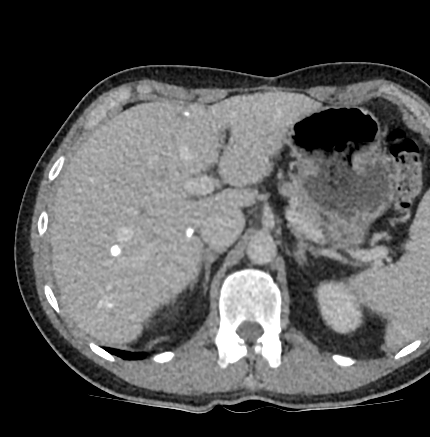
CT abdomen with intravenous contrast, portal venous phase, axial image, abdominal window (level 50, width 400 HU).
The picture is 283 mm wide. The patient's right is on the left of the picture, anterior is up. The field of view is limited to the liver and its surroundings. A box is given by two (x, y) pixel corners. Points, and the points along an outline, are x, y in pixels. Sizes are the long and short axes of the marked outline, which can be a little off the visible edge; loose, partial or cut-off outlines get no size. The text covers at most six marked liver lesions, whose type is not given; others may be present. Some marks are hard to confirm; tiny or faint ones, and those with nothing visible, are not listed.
Findings: Hypoattenuating lesion in the liver, about 3 mm. It is too small to characterize. Its bounding box is (177, 112)-(181, 116).
Impression: Hypoattenuating lesion in the liver, up to 3 mm here.